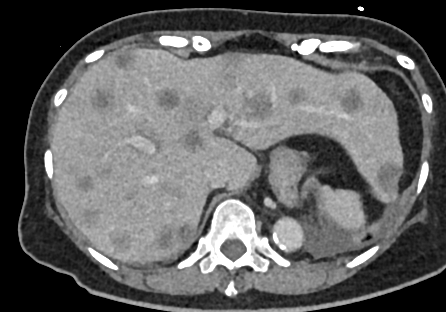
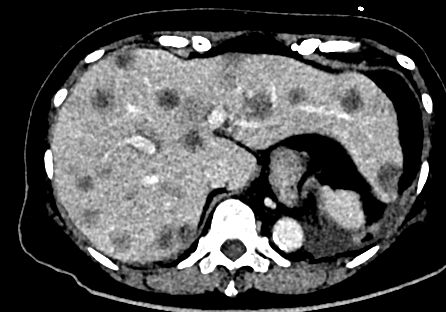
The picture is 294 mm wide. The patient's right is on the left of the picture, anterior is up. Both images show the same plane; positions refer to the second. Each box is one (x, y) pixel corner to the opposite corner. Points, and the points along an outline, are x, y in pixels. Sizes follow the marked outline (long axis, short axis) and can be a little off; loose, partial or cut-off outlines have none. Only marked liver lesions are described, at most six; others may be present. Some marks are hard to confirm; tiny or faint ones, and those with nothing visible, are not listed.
Portal venous abdominal CT, axial image, soft-tissue window, then liver window.
This slice shows 15 marked areas, which belong to 12 liver lesions. (1a) 28 by 17 mm ovoid hypoattenuating part in the liver, outline 175,220 181,220 191,225 194,229 193,238 185,244 177,245 172,248 164,249 158,247 155,244 155,235 157,230 161,226. (2) Rounded poorly enhancing, hypoattenuating focal lesion, 22 by 20 mm, in the liver, outline 257,91 264,92 270,97 272,111 271,114 262,121 249,121 245,119 241,113 240,109 242,101 244,97. (3) Hypoattenuating, poorly enhancing mass lesion, 33 by 14 mm overall, in the liver, outline 164,88 175,91 183,101 188,98 193,98 200,102 203,107 201,114 197,117 189,118 179,107 172,109 165,109 161,107 158,104 156,97 157,93. (4) 20 by 13 mm ovoid hypoattenuating, poorly enhancing focal lesion in the left hepatic lobe, subcapsular, outline 387,162 395,162 399,167 397,186 392,191 384,190 379,184 380,168. (5) Hypoattenuating lesion in the left lobe, subcapsular, at (230, 63). (6) Hypoattenuating, poorly enhancing focal lesion, 17 by 16 mm, in the right liver lobe, anteriorly, outline 102,88 112,91 115,97 115,104 113,108 104,112 98,111 91,104 92,95 96,90. Part 1a is hypoattenuating to the liver parenchyma by about 45 HU (55 versus 100 HU). It enhances only in part, measuring from about 30 to 85 HU.